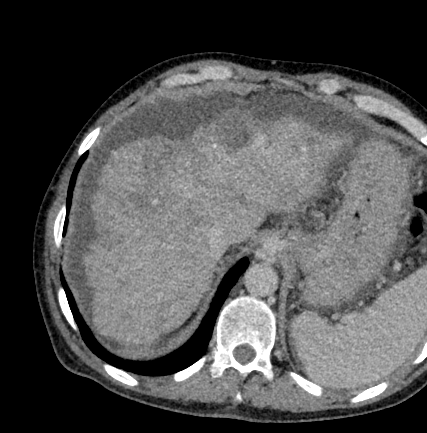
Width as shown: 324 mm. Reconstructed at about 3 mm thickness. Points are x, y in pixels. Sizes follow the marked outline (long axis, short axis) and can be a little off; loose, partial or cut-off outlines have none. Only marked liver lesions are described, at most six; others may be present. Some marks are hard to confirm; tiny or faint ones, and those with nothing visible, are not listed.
CT of the liver, transverse slice, abdominal window (level 60, width 360 HU).
FINDINGS: This slice shows a hypoattenuating mass in the left liver lobe, about 32 x 29 mm. It is hypoattenuating to the liver parenchyma by about 40 HU (45 versus 85 HU).
Conclusion: Hypoattenuating mass, 3.2 cm, in the left liver lobe.